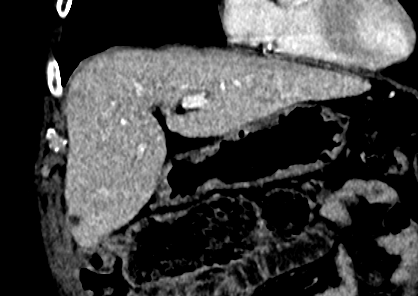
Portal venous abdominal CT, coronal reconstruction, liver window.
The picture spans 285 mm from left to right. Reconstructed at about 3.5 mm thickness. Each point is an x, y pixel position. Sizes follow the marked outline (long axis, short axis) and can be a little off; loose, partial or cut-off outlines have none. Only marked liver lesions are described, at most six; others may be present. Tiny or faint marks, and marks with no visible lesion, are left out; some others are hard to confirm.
There is a hypoattenuating lesion in the right liver lobe, measuring about 0.9 cm. It is too small to characterize. Location on the image: (75, 220).